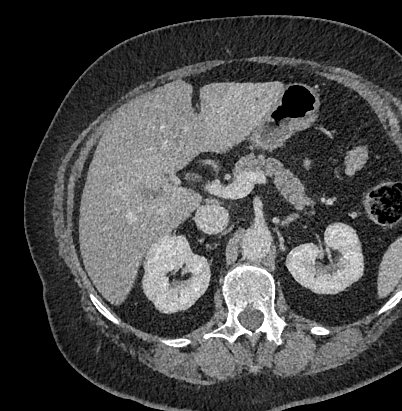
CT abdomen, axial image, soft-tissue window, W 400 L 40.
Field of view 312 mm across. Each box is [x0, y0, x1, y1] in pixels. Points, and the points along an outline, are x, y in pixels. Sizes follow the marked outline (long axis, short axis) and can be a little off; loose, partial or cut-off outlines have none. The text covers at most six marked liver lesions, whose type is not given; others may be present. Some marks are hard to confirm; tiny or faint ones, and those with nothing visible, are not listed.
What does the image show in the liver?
This slice shows a hypoattenuating focal lesion in the right lobe, about 1.5 x 0.8 cm.
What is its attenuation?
Its attenuation is about 35 HU; the adjacent liver is about 80 HU.
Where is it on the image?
Position: [142, 189, 160, 198].